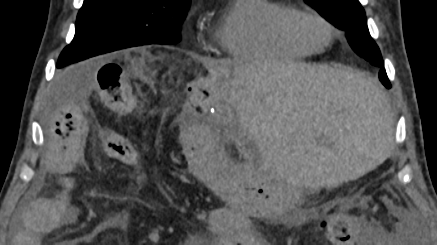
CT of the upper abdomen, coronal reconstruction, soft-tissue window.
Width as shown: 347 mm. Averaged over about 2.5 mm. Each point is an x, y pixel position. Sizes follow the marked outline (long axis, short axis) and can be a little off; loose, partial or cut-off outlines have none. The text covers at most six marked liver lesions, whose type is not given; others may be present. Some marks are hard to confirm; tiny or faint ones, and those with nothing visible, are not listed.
A focal lesion is seen in the left hepatic lobe. Position: (252, 153).